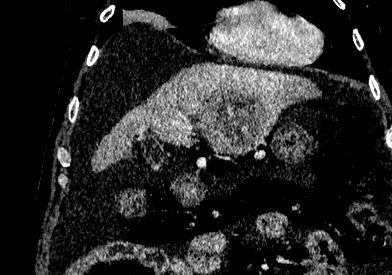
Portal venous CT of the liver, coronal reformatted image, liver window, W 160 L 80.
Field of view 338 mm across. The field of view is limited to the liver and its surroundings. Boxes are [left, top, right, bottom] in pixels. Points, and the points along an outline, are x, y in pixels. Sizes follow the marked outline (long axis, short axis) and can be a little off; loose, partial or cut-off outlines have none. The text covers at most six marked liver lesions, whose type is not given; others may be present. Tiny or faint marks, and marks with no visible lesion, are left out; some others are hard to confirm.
Round hypoattenuating mass in the left lobe, about 58 x 56 mm. It is hypoattenuating to the liver parenchyma by about 30 HU (60 versus 90 HU). Its bounding box is [205, 86, 263, 150].